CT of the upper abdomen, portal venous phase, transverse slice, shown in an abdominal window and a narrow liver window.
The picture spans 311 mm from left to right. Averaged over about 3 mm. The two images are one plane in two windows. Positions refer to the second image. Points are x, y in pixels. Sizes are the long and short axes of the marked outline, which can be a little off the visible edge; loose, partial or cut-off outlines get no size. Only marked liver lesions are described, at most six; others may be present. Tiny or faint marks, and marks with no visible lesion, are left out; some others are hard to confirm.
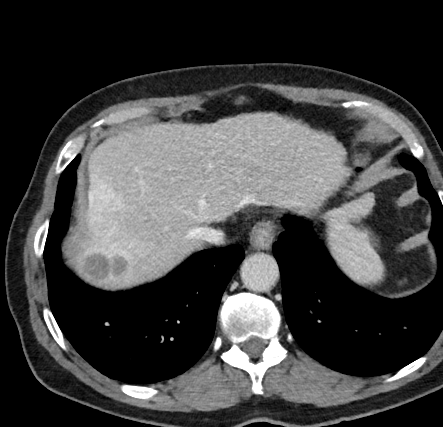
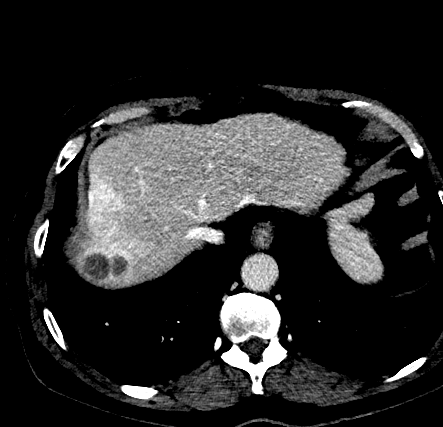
Description: One marked liver lesion appears as two separate parts on this slice. (1a) Ovoid hypoattenuating part, 3.1 x 1.9 cm, in the right hepatic lobe, at (97, 266). (1b) Hypoattenuating part, in the right liver lobe, at (73, 248). Part 1a measures about 60 HU against about 120 HU in the liver around it. It is well defined.